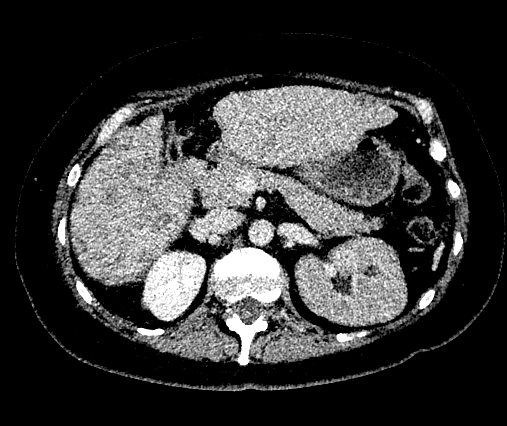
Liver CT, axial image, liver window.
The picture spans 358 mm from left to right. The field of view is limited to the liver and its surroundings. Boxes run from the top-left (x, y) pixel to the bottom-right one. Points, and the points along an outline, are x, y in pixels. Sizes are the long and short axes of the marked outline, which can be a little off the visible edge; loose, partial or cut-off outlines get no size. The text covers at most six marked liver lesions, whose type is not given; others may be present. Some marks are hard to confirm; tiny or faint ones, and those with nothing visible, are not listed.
There is a hypoattenuating lesion in the right hepatic lobe, measuring about 10 by 9 mm. Its attenuation is about 55 HU; the adjacent liver is about 80 HU. Its bounding box is (157, 213) to (171, 225).